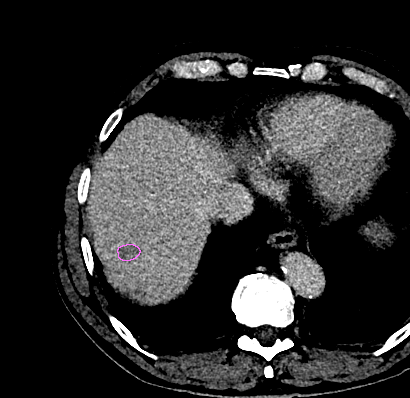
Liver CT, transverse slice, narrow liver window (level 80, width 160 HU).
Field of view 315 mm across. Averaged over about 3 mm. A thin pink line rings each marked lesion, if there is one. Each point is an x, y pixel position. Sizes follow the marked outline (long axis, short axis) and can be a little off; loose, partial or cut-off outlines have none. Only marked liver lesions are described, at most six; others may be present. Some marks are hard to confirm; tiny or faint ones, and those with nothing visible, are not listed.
Description: Hypoattenuating lesion in the right hepatic lobe, about 16 by 11 mm. Its attenuation is about 65 HU; the adjacent liver is about 85 HU.
Summary: Hypoattenuating lesion in the right hepatic lobe, up to 1.6 cm here.